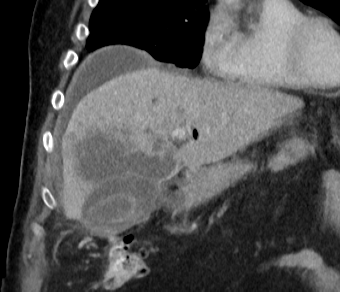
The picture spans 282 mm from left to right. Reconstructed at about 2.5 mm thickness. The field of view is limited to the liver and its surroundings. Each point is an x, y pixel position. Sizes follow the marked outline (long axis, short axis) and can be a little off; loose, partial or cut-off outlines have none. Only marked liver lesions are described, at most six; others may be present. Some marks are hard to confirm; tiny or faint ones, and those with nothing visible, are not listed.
CT of the upper abdomen, portal venous phase, coronal reconstruction, abdominal window (level 60, width 360 HU).
On this image: There is a large poorly enhancing, hypoattenuating lesion in the liver. It is hypoattenuating to the liver parenchyma by about 55 HU (35 versus 90 HU). It lies at (106, 158).
Impression: Large poorly enhancing, hypoattenuating lesion in the liver.